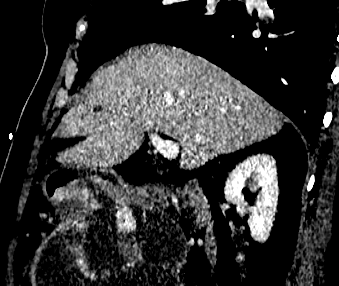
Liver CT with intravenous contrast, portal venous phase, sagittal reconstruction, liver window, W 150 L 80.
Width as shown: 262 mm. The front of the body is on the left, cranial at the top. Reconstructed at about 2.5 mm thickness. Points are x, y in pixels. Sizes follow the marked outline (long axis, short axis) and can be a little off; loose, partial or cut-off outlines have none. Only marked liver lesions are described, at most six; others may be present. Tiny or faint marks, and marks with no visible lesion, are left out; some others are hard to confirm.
On this image: This plane shows a hypoattenuating focal lesion in the liver, about 7 x 5 mm. It is too small to characterize. Position: (97, 108).
IMPRESSION: Hypoattenuating focal lesion in the liver, up to 7 mm here.